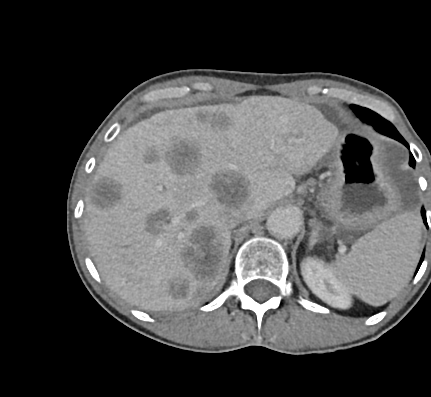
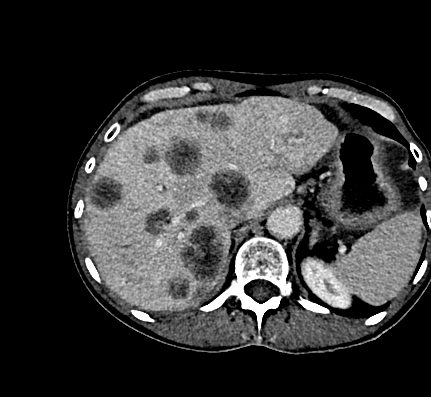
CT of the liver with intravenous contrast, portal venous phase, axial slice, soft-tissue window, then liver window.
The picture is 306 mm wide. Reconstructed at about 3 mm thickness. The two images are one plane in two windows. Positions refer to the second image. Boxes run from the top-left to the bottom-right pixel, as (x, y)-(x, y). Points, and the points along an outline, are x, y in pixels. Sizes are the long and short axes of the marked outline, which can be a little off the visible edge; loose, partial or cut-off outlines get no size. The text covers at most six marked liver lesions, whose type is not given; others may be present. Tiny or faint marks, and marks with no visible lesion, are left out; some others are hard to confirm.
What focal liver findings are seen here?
There are eight marked areas on this slice; they are parts of six liver lesions. (1) Lobulated hypoattenuating lesion, 58 by 33 mm overall, mainly in the right lobe, outline (199, 225) (211, 226) (220, 235) (225, 248) (222, 269) (219, 275) (213, 280) (205, 283) (193, 282) (186, 296) (175, 298) (169, 292) (169, 282) (174, 278) (181, 277) (185, 274) (185, 269) (180, 255) (181, 249) (190, 232). (2) 31 by 26 mm hypoattenuating, poorly enhancing lesion in the liver, outline (224, 171) (237, 172) (248, 181) (248, 200) (239, 208) (227, 208) (219, 203) (209, 187) (211, 177) (215, 173). (3a) Hypoattenuating, poorly enhancing part in the liver, at (183, 156). (4a) Hypoattenuating, poorly enhancing part, in the right liver lobe, at (105, 193). This slice passes near its upper end. (4b) Ovoid poorly enhancing, hypoattenuating part, in the right liver lobe, at (156, 223). This slice passes near its upper end. (5) 26 by 13 mm poorly enhancing, hypoattenuating lesion in the liver, outline (200, 110) (223, 112) (229, 117) (231, 123) (225, 129) (213, 128) (209, 124) (197, 120) (196, 114).
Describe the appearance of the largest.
Lesion 1 measures about 45 HU against about 90 HU in the liver around it. It enhances only in part, measuring from about 25 to 80 HU. Its outline is notched, as when neighboring lesions touch.